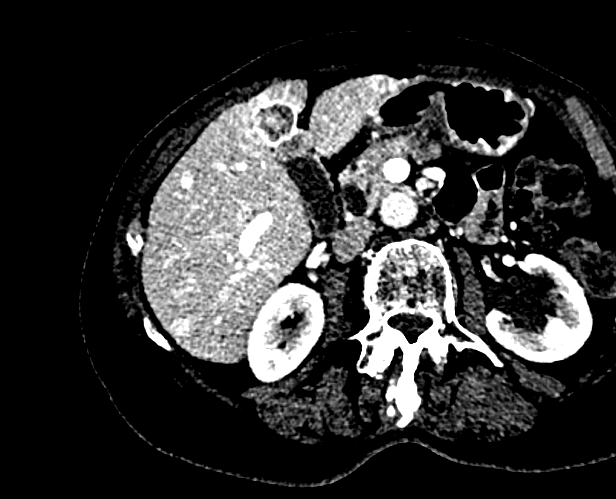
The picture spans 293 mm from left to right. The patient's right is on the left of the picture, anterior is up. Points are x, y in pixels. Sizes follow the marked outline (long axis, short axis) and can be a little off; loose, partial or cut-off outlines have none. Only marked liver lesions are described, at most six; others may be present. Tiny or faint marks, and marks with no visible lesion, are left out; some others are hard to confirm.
Abdominal CT, axial image, liver window.
There is a hypoattenuating focal lesion in the liver, measuring about 1.8 x 1.7 cm. It is hypoattenuating to the liver parenchyma by about 50 HU (120 versus 170 HU).